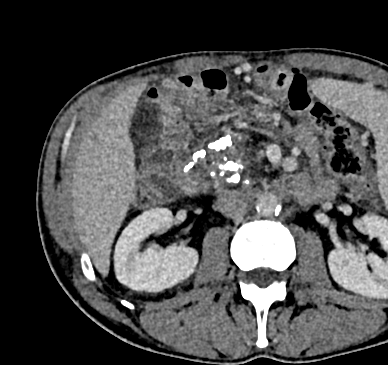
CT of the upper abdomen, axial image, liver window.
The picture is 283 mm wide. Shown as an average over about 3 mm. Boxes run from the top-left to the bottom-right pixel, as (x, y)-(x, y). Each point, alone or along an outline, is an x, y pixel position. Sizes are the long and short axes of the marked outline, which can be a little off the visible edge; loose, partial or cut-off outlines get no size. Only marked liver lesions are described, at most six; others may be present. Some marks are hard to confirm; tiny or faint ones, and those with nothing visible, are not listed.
FINDINGS: This slice shows a hypoattenuating lesion in the right hepatic lobe, about 4 mm. At this size it is too small to characterize. Outline: (93, 135) (96, 135) (96, 139) (92, 139).
IMPRESSION: Hypoattenuating lesion in the right hepatic lobe, up to 4 mm here.